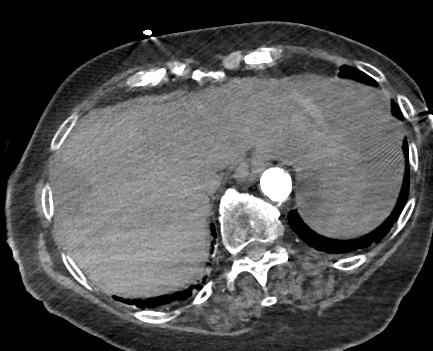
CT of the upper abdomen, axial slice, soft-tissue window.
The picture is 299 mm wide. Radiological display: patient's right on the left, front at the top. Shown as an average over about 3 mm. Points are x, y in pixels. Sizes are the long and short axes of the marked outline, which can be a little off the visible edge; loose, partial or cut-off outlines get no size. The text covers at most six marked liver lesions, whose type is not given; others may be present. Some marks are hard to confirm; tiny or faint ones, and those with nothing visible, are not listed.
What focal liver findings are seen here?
There is a hypoattenuating mass in the right hepatic lobe.
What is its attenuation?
Its attenuation is about 40 HU; the adjacent liver is about 60 HU.
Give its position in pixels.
Position: (69, 187).